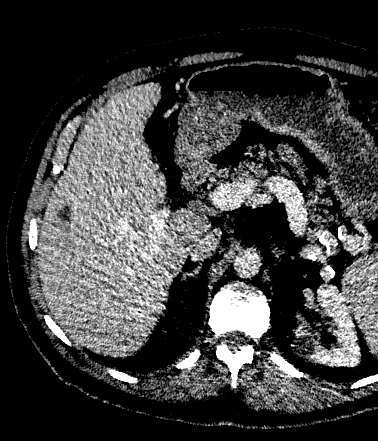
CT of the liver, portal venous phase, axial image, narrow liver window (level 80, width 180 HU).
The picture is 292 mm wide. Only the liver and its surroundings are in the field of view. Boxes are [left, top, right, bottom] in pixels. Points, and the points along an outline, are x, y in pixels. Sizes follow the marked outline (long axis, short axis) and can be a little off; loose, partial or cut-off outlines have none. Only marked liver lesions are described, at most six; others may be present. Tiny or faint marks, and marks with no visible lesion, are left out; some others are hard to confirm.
- Findings: Rounded hypoattenuating lesion in the right liver lobe, about 1.2 x 1.0 cm.
- Appearance: Its attenuation is about 25 HU; the adjacent liver is about 100 HU. Its margin is well defined.
- Position: Its edge follows 64,207 67,207 69,209 70,217 68,220 63,221 59,218 58,211.
- Impression: Rounded hypoattenuating lesion in the right liver lobe, up to 1.2 cm here.